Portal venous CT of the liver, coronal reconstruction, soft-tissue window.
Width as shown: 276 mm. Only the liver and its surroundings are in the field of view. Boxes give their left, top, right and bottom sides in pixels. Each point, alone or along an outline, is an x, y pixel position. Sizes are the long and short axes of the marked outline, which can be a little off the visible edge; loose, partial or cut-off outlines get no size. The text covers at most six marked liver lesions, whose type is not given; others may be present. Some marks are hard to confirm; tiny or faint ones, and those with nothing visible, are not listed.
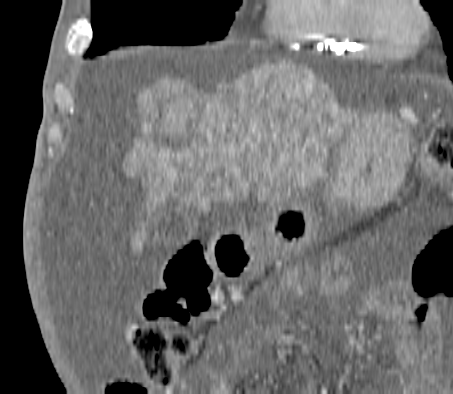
Large lesion mostly in the left hepatic lobe. Location on the image: (275, 126).